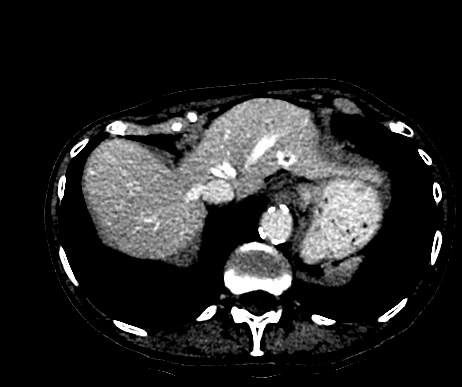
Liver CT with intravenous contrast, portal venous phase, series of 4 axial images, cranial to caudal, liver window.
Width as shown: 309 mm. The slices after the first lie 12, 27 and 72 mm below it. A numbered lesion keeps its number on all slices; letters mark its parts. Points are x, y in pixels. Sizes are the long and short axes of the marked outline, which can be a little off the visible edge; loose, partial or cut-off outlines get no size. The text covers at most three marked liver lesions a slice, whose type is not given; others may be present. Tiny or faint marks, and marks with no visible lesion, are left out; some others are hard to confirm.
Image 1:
(1) Faintly hypoattenuating lesion in the liver. Location on the image: (285, 158).
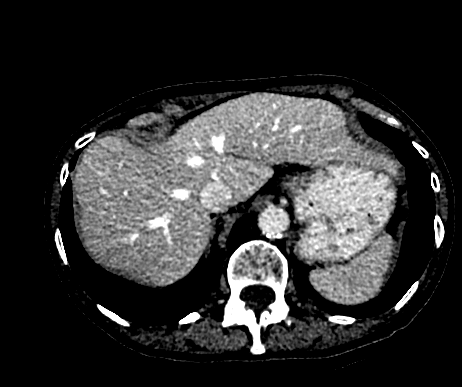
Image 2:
No focal liver lesion is marked on this slice. Liver attenuation is about 120 HU.
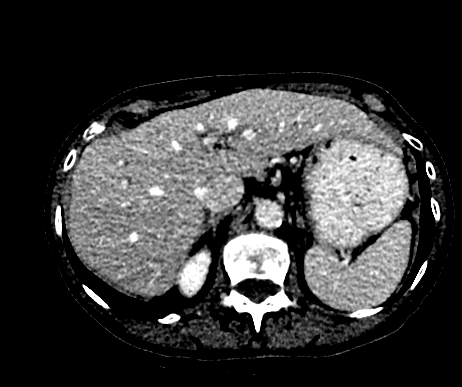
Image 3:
No focal liver lesion is marked on this slice. The liver measures about 120 HU.
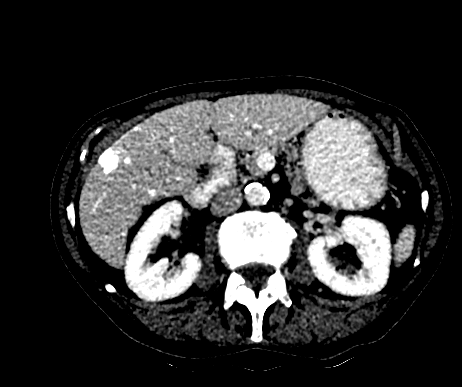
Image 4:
(2) This slice shows a markedly hyperattenuating focal lesion in the right hepatic lobe, about 1.4 x 1.3 cm. It lies at (108, 160).
Impression: Two liver lesions are marked in the scan. The largest has a longest axial diameter of 14 mm over all slices, spans 15 mm from top to bottom and holds about 1.3 mL.